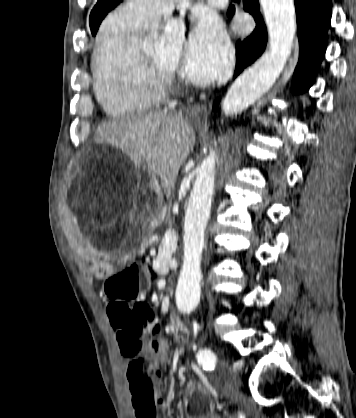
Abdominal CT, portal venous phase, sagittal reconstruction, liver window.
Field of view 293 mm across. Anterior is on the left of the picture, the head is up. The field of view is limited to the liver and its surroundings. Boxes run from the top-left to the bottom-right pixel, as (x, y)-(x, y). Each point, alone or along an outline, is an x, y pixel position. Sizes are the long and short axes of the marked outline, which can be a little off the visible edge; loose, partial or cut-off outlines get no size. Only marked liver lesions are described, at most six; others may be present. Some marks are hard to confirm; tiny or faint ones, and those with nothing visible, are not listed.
There is a hypoattenuating mass lesion in the left liver lobe, measuring about 100 x 74 mm. It measures about 30 HU against about 85 HU in the liver around it. It lies within (65, 141)-(156, 259).